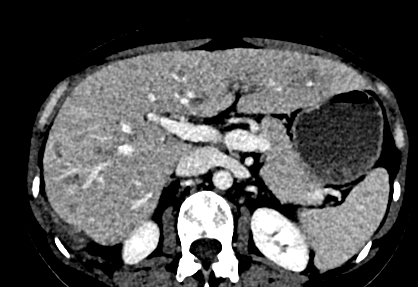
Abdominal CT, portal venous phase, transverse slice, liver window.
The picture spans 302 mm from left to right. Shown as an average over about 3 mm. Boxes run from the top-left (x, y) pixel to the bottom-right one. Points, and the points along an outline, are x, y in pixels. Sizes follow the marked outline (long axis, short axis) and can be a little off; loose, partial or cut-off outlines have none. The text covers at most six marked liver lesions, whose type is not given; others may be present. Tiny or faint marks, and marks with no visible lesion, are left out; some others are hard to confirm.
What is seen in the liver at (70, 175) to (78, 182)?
Hypoattenuating lesion in the right hepatic lobe, about 0.7 cm. It is too small to characterize.
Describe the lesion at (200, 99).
Hypoattenuating focal lesion in the left lobe. It is hypoattenuating to the liver parenchyma by about 40 HU (60 versus 100 HU).
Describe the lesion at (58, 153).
Hypoattenuating focal lesion in the right liver lobe.